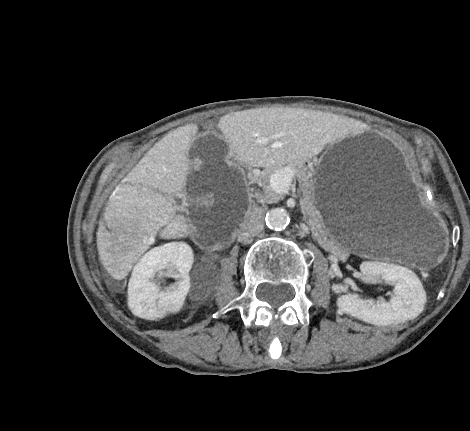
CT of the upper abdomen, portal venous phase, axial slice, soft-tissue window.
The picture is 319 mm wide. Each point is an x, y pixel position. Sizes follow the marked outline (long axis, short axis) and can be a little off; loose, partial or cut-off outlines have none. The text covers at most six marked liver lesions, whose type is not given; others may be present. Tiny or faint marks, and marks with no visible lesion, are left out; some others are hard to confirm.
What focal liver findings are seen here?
This slice shows a hypoattenuating lesion in the right lobe.
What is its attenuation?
Its attenuation is about 90 HU; the adjacent liver is about 110 HU.
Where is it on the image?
It lies at (123, 233).